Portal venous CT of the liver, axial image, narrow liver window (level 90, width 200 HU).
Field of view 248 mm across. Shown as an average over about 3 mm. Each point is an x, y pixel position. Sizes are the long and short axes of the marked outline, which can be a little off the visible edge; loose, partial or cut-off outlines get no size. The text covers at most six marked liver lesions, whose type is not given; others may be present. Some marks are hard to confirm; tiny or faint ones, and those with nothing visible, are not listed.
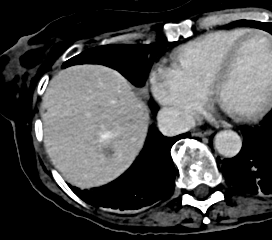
On this image: Two focal liver lesions are marked on this slice. (1) Round hypoattenuating lesion, 11 x 11 mm, in the right hepatic lobe, at (108, 152). (2) Hypoattenuating lesion, 6 x 4 mm, in the right hepatic lobe, at (45, 110). At this size, lesion 2 is too small to characterize. Lesion 1 is hypoattenuating to the liver parenchyma by about 35 HU (80 versus 115 HU).
Impression: Multiple liver lesions in the right lobe, up to 1.1 cm here.